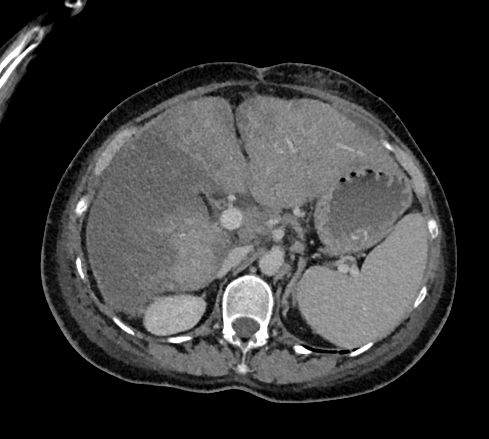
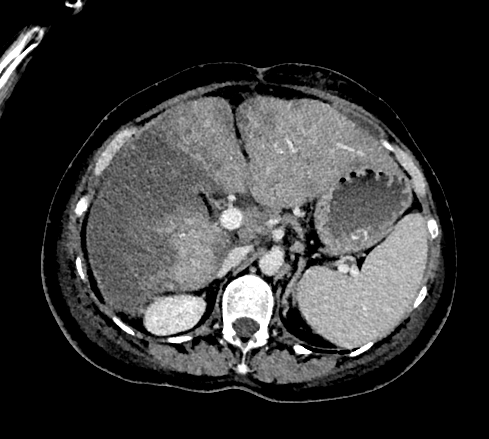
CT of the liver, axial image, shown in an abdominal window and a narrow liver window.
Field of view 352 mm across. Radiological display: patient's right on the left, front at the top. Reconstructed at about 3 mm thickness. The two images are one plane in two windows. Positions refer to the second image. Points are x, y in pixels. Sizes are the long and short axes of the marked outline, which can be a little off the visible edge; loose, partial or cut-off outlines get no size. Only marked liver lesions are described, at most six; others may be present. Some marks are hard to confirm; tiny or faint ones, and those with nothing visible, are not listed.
Two marked liver lesions are seen on this slice. (1) 133 by 69 mm hypoattenuating lesion mostly in the right hepatic lobe, abutting the liver capsule, at (152, 179). (2) Hypoattenuating focal lesion in the left liver lobe, at (269, 117). This slice passes near its lower end. Lesion 1 measures about 25 HU against about 55 HU in the liver around it.